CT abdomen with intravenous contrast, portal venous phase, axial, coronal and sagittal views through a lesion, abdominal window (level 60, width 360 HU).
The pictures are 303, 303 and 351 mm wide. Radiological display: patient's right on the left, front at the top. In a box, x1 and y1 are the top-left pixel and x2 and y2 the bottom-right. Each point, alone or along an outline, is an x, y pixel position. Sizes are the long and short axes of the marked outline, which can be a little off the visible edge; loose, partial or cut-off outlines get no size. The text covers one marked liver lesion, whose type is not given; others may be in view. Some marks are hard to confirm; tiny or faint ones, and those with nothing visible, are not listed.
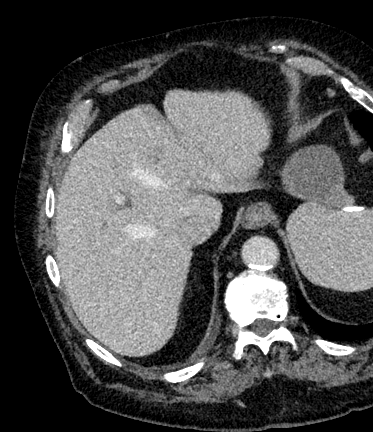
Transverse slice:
Hypoattenuating focal lesion in the liver, abutting the liver capsule. It measures about 80 HU against about 115 HU in the liver around it. Position: (149, 111).
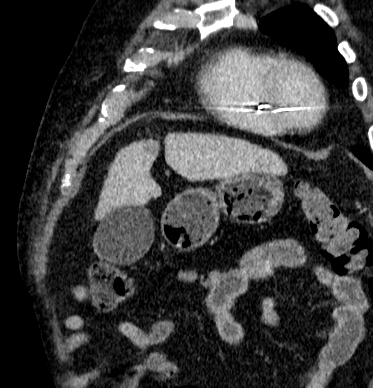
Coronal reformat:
1.1 x 1.0 cm. Its outline runs through 148,143 153,143 156,145 156,152 154,154 145,152 144,146.
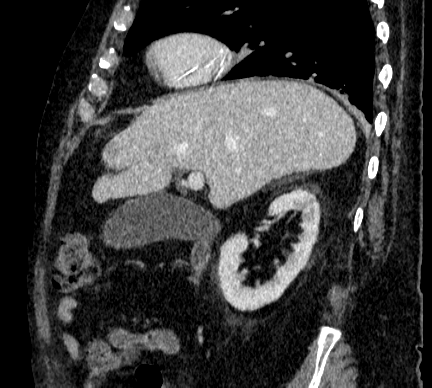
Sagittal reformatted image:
1.1 x 1.0 cm. Outline: 111,143 116,144 117,150 116,153 114,154 109,154 106,152 107,145.
IMPRESSION: Hypoattenuating focal lesion in the liver.